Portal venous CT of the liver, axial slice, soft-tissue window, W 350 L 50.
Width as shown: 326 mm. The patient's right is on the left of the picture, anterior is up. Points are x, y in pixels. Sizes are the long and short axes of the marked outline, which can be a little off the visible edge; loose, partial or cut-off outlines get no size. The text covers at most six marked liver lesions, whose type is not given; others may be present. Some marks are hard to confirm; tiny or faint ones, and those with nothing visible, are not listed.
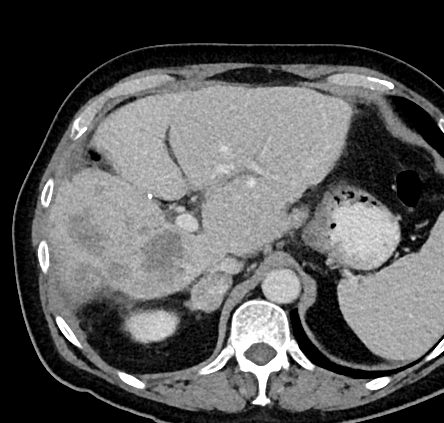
Large hypoattenuating lesion in the right liver lobe, subcapsular. Position: (116, 284).